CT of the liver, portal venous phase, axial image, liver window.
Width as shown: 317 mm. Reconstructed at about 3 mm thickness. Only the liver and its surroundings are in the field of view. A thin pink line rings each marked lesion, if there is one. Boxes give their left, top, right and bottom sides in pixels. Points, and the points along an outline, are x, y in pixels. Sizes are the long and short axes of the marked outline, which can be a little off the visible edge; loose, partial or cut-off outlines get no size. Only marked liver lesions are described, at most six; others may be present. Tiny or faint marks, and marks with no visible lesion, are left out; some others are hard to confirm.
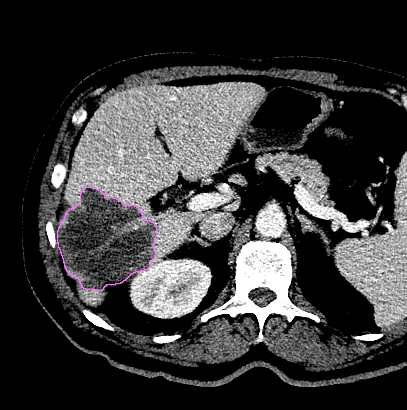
- Findings: This slice shows a rounded hypoattenuating mass lesion in the right hepatic lobe, about 8.0 x 7.7 cm.
- Appearance: Its attenuation is about 30 HU; the adjacent liver is about 95 HU.
- Impression: Rounded hypoattenuating mass lesion in the right hepatic lobe, 8.0 cm on this slice.